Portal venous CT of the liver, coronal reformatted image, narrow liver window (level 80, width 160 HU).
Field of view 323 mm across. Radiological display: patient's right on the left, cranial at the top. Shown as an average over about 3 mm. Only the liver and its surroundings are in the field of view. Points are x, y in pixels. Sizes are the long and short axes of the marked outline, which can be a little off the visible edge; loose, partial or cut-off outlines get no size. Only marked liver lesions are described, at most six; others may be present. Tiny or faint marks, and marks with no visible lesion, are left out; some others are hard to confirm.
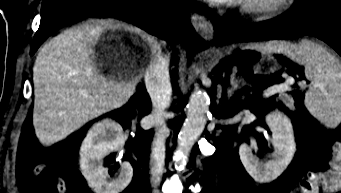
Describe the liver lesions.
This plane shows a round hypoattenuating mass mainly in the right lobe, about 58 by 52 mm.
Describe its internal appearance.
It is hypoattenuating to the liver parenchyma by about 60 HU (30 versus 90 HU).